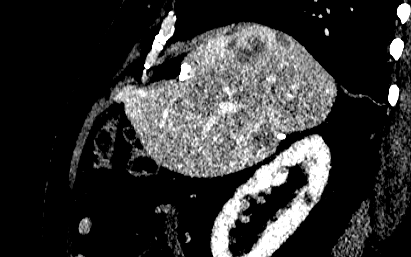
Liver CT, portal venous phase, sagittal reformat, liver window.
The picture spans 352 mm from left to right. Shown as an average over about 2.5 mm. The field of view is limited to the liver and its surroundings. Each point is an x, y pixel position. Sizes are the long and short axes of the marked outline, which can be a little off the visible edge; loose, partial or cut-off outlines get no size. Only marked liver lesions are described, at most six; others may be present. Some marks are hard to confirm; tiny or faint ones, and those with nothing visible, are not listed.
There are four marked areas on this plane; they are parts of three liver lesions. (1a) Poorly enhancing, hypoattenuating part, in the right lobe, at (255, 47). This plane passes near its edge. (2) Poorly enhancing, hypoattenuating lesion in the right lobe, at (262, 140). Only its margin lies in this plane. (3) Hypoattenuating lesion, 1.3 x 1.0 cm, in the right lobe, toward the back, abutting the liver capsule, at (281, 38). (1b) Hypoattenuating part, in the right lobe, at (232, 44). This plane passes near its edge. Part 1a's attenuation is about 60 HU; the adjacent liver is about 100 HU.